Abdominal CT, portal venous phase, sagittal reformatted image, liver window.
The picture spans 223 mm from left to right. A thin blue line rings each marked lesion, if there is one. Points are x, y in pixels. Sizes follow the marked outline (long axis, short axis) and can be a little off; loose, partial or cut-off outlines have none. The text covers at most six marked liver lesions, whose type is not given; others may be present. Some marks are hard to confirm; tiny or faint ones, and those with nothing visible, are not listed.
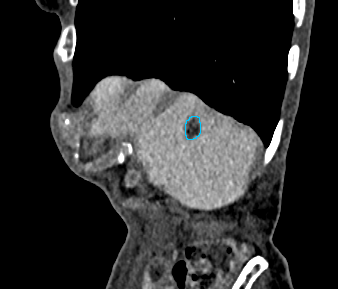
Findings: This plane shows an ovoid hypoattenuating, poorly enhancing lesion in the right liver lobe, about 1.5 x 1.0 cm. Its attenuation is about 45 HU; the adjacent liver is about 120 HU. Its margin is well defined.
IMPRESSION: Ovoid hypoattenuating, poorly enhancing lesion in the right liver lobe, up to 1.5 cm here.